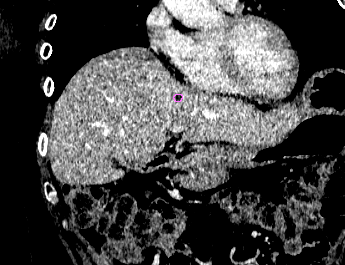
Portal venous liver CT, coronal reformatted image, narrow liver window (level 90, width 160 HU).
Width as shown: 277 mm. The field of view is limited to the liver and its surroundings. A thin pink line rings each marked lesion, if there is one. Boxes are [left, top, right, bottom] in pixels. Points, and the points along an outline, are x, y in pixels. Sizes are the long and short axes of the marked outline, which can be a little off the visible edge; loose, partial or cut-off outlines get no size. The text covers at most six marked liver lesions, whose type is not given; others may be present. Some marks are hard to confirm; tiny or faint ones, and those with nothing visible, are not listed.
Description: There is a hypoattenuating lesion in the liver, measuring about 6 mm. It is too small to characterize.
Impression: Hypoattenuating lesion in the liver, up to 6 mm here.